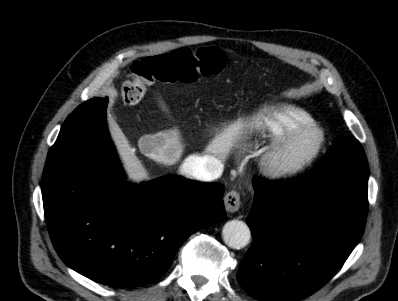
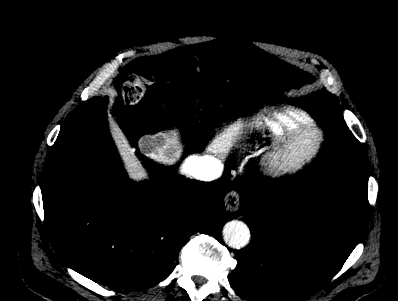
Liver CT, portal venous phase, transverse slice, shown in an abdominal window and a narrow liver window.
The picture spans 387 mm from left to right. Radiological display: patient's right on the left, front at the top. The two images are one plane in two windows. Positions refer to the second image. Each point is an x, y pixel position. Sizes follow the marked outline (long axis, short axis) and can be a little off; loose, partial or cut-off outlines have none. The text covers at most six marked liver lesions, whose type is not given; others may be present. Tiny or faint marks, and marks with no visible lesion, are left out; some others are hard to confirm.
On this image: An oval hypoattenuating lesion is seen in the liver, subcapsular. It is larger on the slices below. It measures about 75 HU against about 110 HU in the liver around it. Position: (159, 145).
Impression: Oval hypoattenuating lesion in the liver.